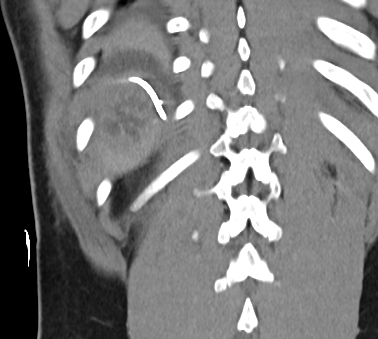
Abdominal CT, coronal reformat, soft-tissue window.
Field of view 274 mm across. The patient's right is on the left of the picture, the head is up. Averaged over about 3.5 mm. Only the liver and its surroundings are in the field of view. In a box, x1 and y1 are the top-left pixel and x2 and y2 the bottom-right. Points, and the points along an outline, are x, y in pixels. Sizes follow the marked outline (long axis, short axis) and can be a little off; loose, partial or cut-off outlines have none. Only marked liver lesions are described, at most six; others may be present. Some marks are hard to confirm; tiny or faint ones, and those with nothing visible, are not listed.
On this image: A hypoattenuating lesion is seen in the right lobe; it measures about 4.3 x 3.6 cm on this plane. It is hypoattenuating to the liver parenchyma by about 25 HU (40 versus 65 HU). It lies within x1=100 y1=86 x2=148 y2=138.
Impression: Hypoattenuating lesion in the right lobe, up to 4.3 cm here.